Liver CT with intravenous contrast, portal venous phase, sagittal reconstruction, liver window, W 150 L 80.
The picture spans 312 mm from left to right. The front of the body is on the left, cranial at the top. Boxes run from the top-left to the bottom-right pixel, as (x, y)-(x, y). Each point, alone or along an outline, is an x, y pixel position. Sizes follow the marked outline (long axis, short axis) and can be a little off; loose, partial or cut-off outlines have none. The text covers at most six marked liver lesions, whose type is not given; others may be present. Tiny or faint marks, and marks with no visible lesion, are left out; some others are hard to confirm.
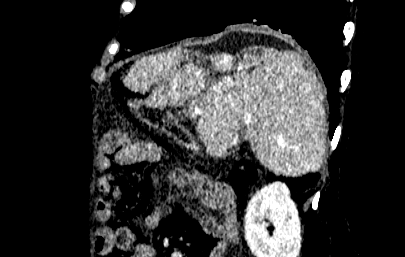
- Findings: A faintly hypoattenuating lesion is seen in the right hepatic lobe.
- Appearance: Its attenuation is about 85 HU; the adjacent liver is about 100 HU. It could be a cluster of lesions or two adjacent lesions that have merged.
- Position: It lies at (254, 55).
- Impression: Faintly hypoattenuating lesion in the right hepatic lobe.